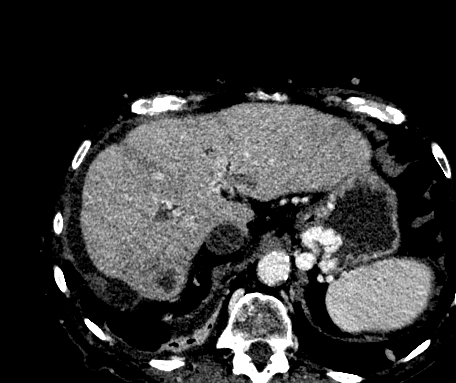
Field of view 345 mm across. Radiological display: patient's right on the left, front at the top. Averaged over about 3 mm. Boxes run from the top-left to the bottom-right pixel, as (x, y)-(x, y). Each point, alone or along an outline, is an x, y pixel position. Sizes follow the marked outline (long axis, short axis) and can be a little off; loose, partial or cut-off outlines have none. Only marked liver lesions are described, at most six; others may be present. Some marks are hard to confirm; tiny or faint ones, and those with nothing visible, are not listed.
CT of the liver, portal venous phase, transverse slice, narrow liver window (level 100, width 180 HU).
Hypoattenuating, poorly enhancing focal lesion in the right liver lobe, posteriorly. It is larger on the slices above. It is hypoattenuating to the liver parenchyma by about 40 HU (50 versus 90 HU). Position: (167, 279).